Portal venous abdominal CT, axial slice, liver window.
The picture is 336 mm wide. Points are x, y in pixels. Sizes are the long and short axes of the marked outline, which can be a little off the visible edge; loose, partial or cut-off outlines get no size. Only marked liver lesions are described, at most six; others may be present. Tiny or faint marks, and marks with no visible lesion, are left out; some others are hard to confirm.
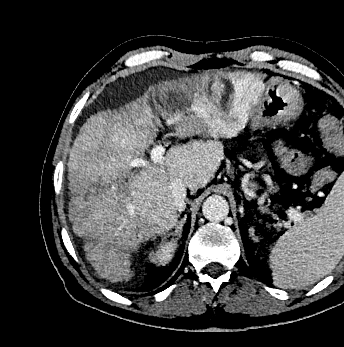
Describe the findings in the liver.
Two marked liver lesions are seen on this slice. (1) 36 by 27 mm oval hypoattenuating mass in the left lobe, at (220, 90). (2) 35 by 25 mm oval hypoattenuating lesion mostly in the left hepatic lobe, at (175, 101).
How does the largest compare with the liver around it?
Lesion 1 measures about 50 HU against about 80 HU in the liver around it. It enhances only in part, measuring from about 15 to 80 HU.